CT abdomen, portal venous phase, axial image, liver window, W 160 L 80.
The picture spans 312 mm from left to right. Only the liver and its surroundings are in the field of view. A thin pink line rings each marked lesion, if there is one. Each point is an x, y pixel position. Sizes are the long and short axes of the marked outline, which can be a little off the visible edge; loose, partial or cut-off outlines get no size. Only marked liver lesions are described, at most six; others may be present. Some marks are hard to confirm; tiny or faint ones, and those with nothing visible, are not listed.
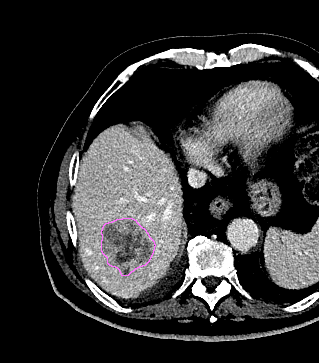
FINDINGS: There is a round hypoattenuating mass lesion in the right hepatic lobe, posteriorly, measuring about 55 by 51 mm. It is hypoattenuating to the liver parenchyma by about 35 HU (70 versus 105 HU).
Impression: Round hypoattenuating mass lesion in the right hepatic lobe, 5.5 cm on this slice.